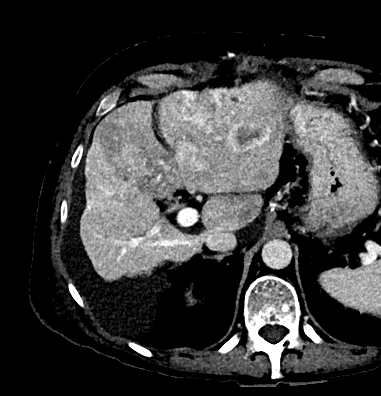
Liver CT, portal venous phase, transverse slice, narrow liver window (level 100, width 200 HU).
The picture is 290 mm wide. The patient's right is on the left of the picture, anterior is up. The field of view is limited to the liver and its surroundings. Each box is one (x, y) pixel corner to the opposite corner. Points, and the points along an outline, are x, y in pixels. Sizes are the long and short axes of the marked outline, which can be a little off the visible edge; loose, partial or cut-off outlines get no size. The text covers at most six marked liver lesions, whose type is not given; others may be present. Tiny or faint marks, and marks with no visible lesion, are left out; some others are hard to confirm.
This slice shows six marked areas, which belong to four liver lesions. (1a) Lobulated slightly hypoattenuating part, mostly in the right hepatic lobe, at (156, 180). This slice passes near its lower end. (1b) Hypoattenuating part, in the right liver lobe, toward the front, at (109, 134). This slice passes near its lower end. (2) Hypoattenuating lesion, in the left lobe, at (245, 135). (3) Hypoattenuating focal lesion in the left liver lobe, at (205, 99). This slice passes near its upper end. (1c) Hypoattenuating part, in the right hepatic lobe, at (122, 171). It is larger on the slices above. (4) Hypoattenuating lesion, 4 mm, in the left lobe, within (231, 97) to (236, 101). At this size, lesion 4 is too small to characterize. Part 1a is hypoattenuating to the liver parenchyma by about 15 HU (100 versus 115 HU). Its outline is notched, as when neighboring lesions touch.